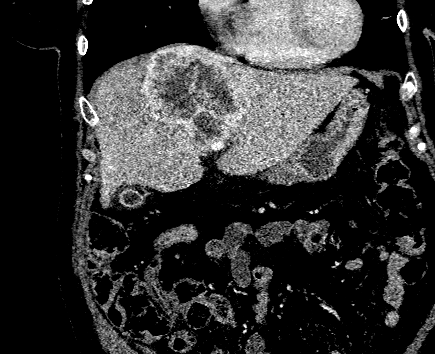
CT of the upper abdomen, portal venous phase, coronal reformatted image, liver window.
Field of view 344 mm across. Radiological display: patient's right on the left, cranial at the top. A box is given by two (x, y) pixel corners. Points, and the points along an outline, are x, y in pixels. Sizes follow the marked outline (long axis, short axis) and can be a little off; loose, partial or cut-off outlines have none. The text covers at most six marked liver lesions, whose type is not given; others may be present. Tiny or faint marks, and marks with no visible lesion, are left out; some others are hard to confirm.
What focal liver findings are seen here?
A large mass with heterogeneous contrast enhancement is seen in the liver, abutting the liver capsule.
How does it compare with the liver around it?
It is partially enhancing, ranging from about 15 to 120 HU. It could be a cluster of lesions or two adjacent lesions that have merged.
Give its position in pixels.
Position: (189, 85).